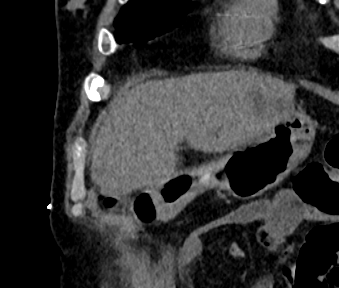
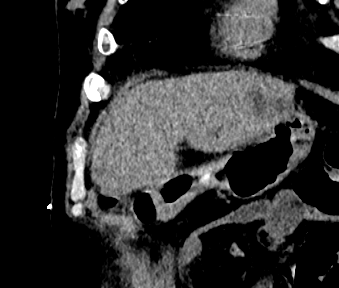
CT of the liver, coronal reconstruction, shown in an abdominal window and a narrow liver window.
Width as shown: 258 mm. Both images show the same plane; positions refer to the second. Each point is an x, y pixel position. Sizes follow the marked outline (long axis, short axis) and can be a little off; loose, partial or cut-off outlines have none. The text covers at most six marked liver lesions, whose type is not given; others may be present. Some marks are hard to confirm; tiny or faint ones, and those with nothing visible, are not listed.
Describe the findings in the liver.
Oval lesion in the left lobe, about 35 by 21 mm.